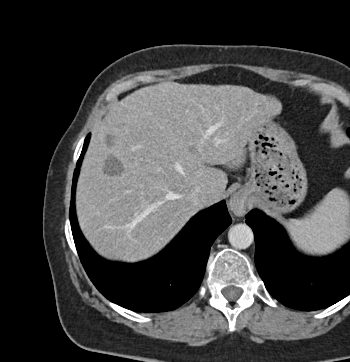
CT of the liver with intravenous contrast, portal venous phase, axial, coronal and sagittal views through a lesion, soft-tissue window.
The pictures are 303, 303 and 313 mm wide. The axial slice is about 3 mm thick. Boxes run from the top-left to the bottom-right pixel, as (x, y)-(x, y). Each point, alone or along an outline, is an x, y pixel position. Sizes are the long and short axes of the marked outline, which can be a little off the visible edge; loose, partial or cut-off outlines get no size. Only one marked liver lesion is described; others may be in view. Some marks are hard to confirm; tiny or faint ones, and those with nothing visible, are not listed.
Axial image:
This slice shows a hypoattenuating focal lesion in the right hepatic lobe, about 19 by 17 mm. Its attenuation is about 30 HU; the adjacent liver is about 85 HU. It is well circumscribed. Its outline runs through (108, 156) (113, 156) (120, 161) (123, 167) (123, 171) (120, 174) (109, 175) (103, 171) (104, 162).
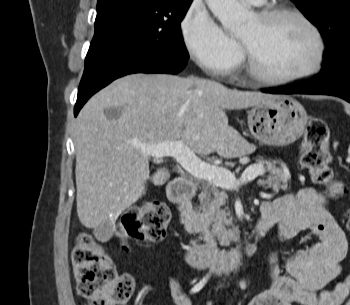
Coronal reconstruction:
18 by 13 mm. Its outline runs through (108, 106) (121, 106) (122, 107) (121, 115) (116, 119) (107, 118) (104, 115) (104, 109).
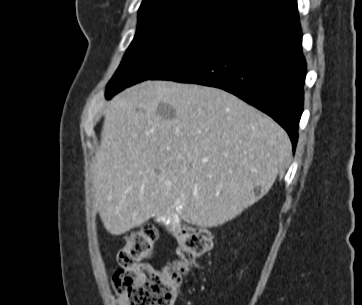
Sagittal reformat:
19 by 15 mm. Its outline runs through (160, 102) (168, 103) (174, 107) (175, 117) (173, 119) (165, 119) (157, 115) (156, 110).
Impression: The lesion spans 18 mm transverse, 18 mm anteroposterior and 16 mm craniocaudal, volume about 2.6 mL.